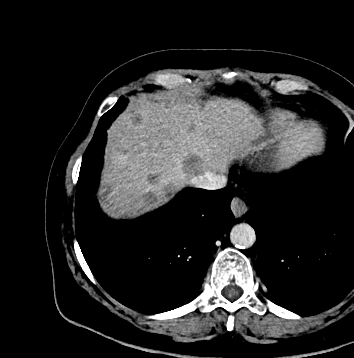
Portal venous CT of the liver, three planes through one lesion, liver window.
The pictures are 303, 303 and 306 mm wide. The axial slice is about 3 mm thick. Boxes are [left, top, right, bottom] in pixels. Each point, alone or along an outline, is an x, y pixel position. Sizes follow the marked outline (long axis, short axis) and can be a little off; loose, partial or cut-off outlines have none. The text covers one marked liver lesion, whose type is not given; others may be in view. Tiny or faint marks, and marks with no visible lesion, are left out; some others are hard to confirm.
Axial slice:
Hypoattenuating, poorly enhancing lesion in the liver, about 20 by 19 mm. Its attenuation is about 60 HU; the adjacent liver is about 90 HU. Position: [182, 154, 203, 175].
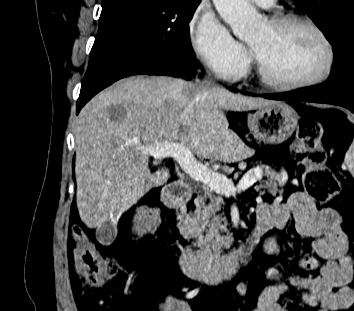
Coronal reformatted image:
Location on the image: (191, 90).
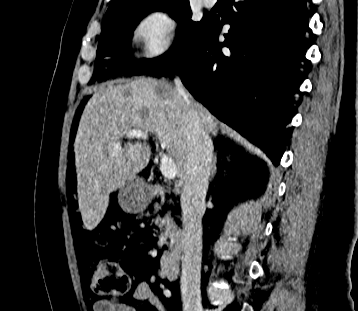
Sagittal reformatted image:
19 by 16 mm. Position: [154, 81, 175, 98].
Summary: Hypoattenuating, poorly enhancing lesion in the liver.